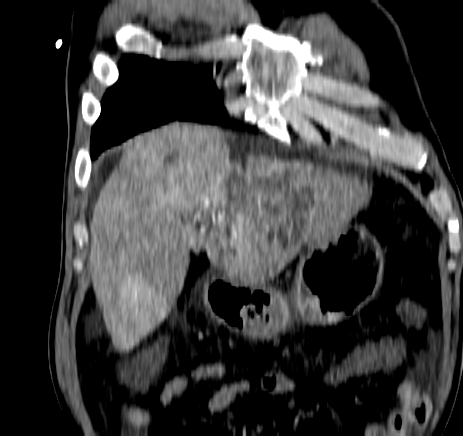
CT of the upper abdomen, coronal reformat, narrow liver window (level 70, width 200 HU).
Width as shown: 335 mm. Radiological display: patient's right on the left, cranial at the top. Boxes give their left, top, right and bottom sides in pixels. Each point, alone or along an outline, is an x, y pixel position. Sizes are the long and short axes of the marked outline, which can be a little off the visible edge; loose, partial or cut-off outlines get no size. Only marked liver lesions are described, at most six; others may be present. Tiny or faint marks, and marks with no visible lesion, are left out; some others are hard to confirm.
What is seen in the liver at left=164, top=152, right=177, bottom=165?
Hypoattenuating focal lesion in the liver, about 12 x 10 mm. It is hypoattenuating to the liver parenchyma by about 35 HU (45 versus 80 HU).
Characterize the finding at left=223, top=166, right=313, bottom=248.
Lobulated faintly hypoattenuating lesion in the left hepatic lobe, about 73 x 52 mm overall. Its attenuation is about 55 HU; the adjacent liver is about 70 HU. It may consist of adjoining lesions.
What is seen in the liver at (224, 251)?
Lobulated slightly hypoattenuating lesion in the left hepatic lobe. It is hypoattenuating to the liver parenchyma by about 15 HU (65 versus 80 HU). It could be a cluster of lesions or two adjacent lesions that have merged.